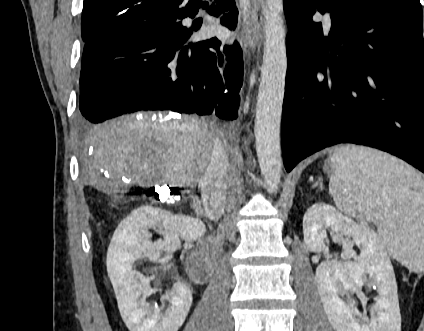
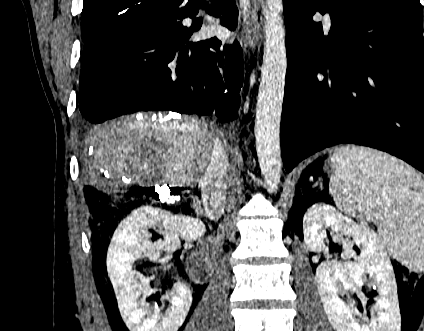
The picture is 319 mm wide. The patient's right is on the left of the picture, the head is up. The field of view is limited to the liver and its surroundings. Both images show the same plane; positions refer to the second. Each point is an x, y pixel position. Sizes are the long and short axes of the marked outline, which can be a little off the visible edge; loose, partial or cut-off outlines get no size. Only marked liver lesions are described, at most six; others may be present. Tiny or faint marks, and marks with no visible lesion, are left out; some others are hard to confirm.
CT of the upper abdomen with intravenous contrast, portal venous phase, coronal reconstruction, shown in an abdominal window and a narrow liver window.
Findings: There is a hypoattenuating lesion in the right lobe. Its attenuation is about 65 HU; the adjacent liver is about 90 HU. Location on the image: (147, 157).
IMPRESSION: Hypoattenuating lesion in the right lobe.